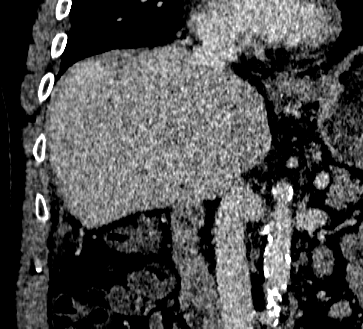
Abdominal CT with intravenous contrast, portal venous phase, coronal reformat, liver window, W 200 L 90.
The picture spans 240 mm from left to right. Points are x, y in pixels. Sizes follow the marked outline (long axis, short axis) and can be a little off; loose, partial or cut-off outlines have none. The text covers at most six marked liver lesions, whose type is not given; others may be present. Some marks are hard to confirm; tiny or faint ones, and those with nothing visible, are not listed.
No marked lesion here. The liver measures about 95 HU.